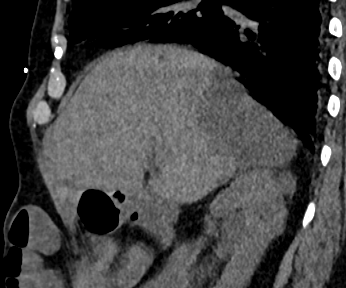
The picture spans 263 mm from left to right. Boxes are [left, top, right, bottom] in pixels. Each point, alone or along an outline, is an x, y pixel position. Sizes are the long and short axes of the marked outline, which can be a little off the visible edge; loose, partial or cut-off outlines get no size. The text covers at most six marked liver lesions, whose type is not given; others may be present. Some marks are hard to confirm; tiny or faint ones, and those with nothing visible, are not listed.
CT of the liver, sagittal reconstruction, abdominal window (level 60, width 360 HU).
- Findings: There is a lesion in the right hepatic lobe, subcapsular, measuring about 8.1 x 5.0 cm.
- Position: Its bounding box is [197, 67, 282, 166].
- Impression: Lesion, 8.1 cm, in the right hepatic lobe.